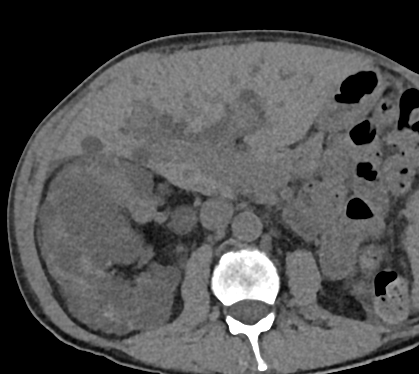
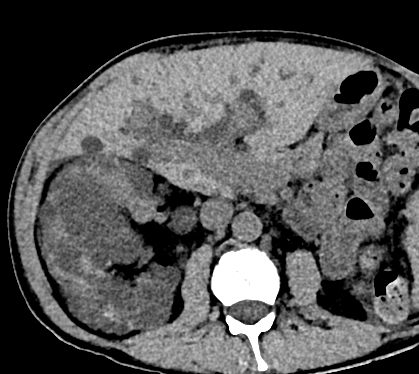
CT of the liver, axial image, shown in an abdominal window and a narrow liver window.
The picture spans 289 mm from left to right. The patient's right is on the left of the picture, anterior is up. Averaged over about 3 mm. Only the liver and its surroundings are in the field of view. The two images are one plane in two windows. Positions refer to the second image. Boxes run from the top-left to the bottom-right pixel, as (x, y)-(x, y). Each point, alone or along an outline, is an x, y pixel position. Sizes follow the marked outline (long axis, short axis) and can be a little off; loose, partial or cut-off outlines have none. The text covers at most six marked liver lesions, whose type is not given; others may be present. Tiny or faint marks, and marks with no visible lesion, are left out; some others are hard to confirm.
Description: This slice shows at least two marked liver lesions. (1) Large hypoattenuating lesion in the liver, at (162, 137). (2) 1.6 x 1.4 cm hypoattenuating lesion in the right liver lobe, within (81, 136)-(102, 155).
Conclusion: Multiple liver lesions in both lobes.